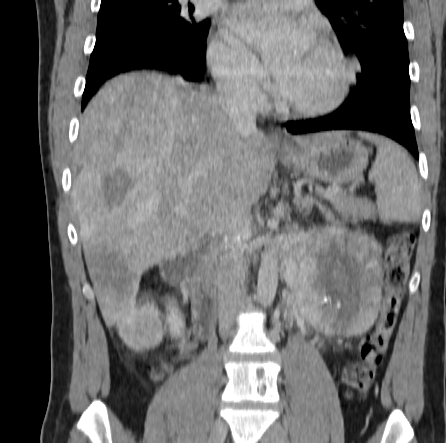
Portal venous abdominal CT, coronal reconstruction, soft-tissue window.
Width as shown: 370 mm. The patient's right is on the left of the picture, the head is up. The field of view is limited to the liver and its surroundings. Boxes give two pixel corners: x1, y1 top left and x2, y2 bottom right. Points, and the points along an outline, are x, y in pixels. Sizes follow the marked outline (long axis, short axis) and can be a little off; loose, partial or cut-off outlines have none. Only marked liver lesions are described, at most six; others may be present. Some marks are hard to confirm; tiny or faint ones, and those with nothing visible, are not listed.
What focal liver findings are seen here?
This plane shows at least two marked liver lesions. (1) Large mass lesion with heterogeneous contrast enhancement in the right hepatic lobe, at (124, 134). (2) 57 by 33 mm poorly enhancing, hypoattenuating lesion in the right liver lobe, subcapsular, within x1=86 y1=243 x2=133 y2=307.
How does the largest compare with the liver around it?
Lesion 1 ranges from about 50 to 105 HU.